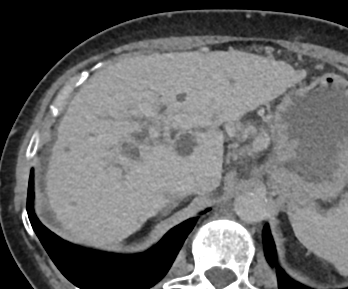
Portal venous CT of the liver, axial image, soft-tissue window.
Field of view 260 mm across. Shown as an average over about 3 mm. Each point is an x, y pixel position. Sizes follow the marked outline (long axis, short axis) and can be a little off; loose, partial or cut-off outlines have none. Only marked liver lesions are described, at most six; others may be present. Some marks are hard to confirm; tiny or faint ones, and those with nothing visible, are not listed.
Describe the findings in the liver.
Five marked liver lesions are seen on this slice. (1) Rounded hypoattenuating lesion, 18 by 16 mm, in the liver, at (184, 145). (2) Hypoattenuating focal lesion, 8 mm, in the liver, at (180, 97). (3) 4 mm hypoattenuating focal lesion in the right hepatic lobe, at (67, 149). (4) Hypoattenuating focal lesion, 4 mm, in the left hepatic lobe, at (231, 81). (5) 3 mm hypoattenuating focal lesion in the left lobe, at (214, 118). Lesions 2, 3, 4 and 5 are too small to characterize.
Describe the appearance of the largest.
Lesion 1's attenuation is about 15 HU; the adjacent liver is about 100 HU. Its margin is well defined.